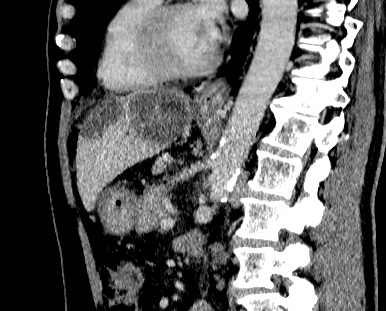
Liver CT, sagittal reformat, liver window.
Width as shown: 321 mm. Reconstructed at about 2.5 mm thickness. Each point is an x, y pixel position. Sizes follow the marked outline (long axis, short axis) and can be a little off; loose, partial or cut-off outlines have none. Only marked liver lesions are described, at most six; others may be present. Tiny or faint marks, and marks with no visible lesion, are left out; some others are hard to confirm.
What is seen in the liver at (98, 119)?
Hypoattenuating mass in the left hepatic lobe, subcapsular, about 4.4 x 2.3 cm. It measures about 35 HU against about 85 HU in the liver around it.
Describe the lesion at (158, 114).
Rounded hypoattenuating mass lesion in the left hepatic lobe, about 5.3 x 5.0 cm. Its attenuation is about 35 HU; the adjacent liver is about 80 HU.